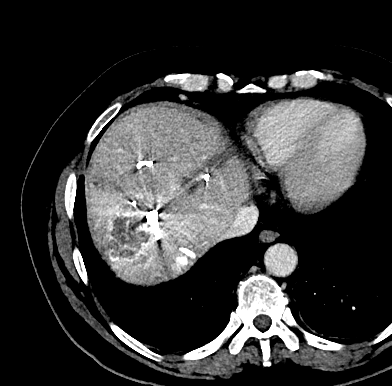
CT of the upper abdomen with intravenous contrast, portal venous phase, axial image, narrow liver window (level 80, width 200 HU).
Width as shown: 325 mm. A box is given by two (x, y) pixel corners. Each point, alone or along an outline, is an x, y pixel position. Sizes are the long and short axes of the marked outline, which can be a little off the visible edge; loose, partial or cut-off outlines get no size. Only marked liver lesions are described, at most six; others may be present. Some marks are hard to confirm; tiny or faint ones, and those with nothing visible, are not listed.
{"findings": "Large lesion in the right liver lobe.", "position": "It lies at (143, 246).", "impression": "Large lesion in the right liver lobe."}